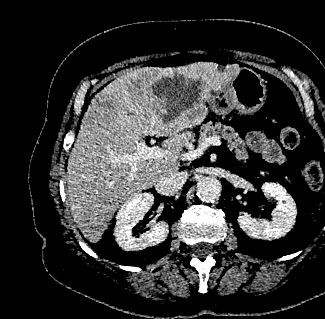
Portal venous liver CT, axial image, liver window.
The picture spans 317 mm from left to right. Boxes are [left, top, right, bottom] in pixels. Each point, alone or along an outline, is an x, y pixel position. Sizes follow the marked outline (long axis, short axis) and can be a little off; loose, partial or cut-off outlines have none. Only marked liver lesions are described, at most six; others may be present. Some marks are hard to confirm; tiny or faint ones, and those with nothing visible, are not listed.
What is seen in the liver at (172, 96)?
Large lobulated poorly enhancing, hypoattenuating mass mainly in the left lobe. It is hypoattenuating to the liver parenchyma by about 45 HU (35 versus 80 HU). It may consist of adjoining lesions.
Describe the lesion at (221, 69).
Hypoattenuating lesion in the left lobe, subcapsular, about 6 mm. At this size it is too small to characterize.
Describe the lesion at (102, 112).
Mildly hypoattenuating mass lesion mainly in the right lobe. Its attenuation is about 70 HU; the adjacent liver is about 80 HU.